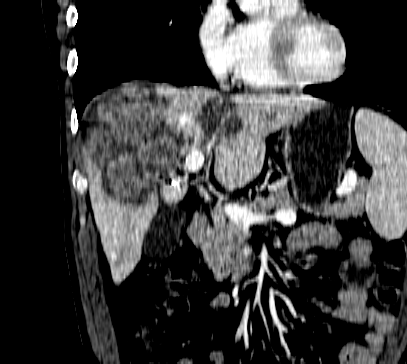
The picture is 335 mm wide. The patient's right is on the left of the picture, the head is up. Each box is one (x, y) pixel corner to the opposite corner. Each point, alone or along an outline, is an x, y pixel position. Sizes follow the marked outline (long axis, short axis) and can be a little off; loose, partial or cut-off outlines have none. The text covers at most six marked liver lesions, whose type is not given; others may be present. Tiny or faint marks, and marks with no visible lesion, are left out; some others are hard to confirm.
Liver CT, portal venous phase, coronal reformat, narrow liver window (level 90, width 160 HU).
{"findings": "One marked liver lesion appears as two separate parts on this plane. (1a) Large hypoattenuating part, mainly in the right lobe, at (145, 149). (1b) Hypoattenuating, poorly enhancing part, 40 by 37 mm, in the liver, outline 208,97 229,97 229,99 232,100 233,103 236,103 236,111 242,121 242,126 239,132 235,132 234,135 227,135 226,139 204,139 197,118 198,115 200,114 203,103 206,102.", "appearance": "Part 1a measures about 65 HU against about 110 HU in the liver around it. It could be a cluster of lesions or two adjacent lesions that have merged."}